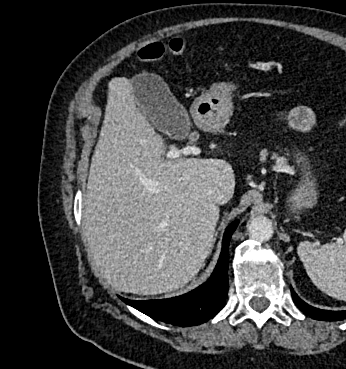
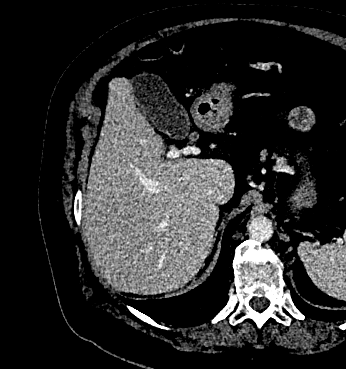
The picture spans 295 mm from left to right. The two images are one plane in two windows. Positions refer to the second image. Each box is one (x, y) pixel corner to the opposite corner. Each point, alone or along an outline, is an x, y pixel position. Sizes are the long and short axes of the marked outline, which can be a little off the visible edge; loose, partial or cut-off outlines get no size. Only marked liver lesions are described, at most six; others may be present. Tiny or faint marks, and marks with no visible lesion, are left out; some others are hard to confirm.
Portal venous liver CT, transverse slice, soft-tissue window, then liver window.
- Findings: No focal liver lesion is marked on this slice. Liver attenuation is about 90 HU.